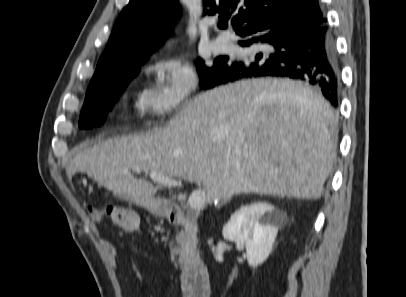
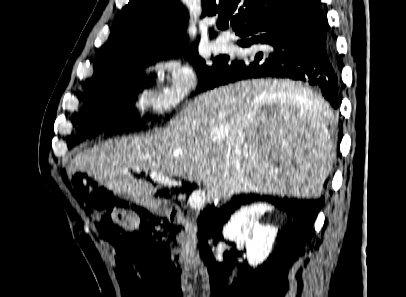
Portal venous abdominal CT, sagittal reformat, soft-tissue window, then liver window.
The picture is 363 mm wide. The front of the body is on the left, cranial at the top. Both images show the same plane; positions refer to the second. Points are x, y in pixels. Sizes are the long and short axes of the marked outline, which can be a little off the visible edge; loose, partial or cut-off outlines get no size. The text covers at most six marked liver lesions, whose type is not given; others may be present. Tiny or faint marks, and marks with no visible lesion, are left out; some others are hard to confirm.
FINDINGS: There is a mildly hypoattenuating lesion in the right lobe, measuring about 97 x 80 mm. It measures about 80 HU against about 95 HU in the liver around it.
IMPRESSION: Mildly hypoattenuating lesion in the right lobe, up to 9.7 cm here.